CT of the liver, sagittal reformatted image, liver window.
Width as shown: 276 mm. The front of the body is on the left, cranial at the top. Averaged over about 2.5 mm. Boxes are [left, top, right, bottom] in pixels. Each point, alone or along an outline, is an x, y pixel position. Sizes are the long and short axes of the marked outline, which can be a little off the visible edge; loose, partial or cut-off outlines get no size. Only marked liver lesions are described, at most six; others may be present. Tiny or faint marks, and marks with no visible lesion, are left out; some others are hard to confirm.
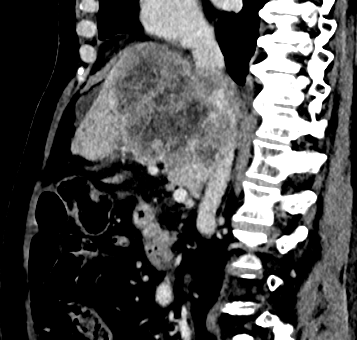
On this image: This plane shows a hypoattenuating mass mostly in the left hepatic lobe, about 108 x 80 mm. It measures about 55 HU against about 90 HU in the liver around it. Its attenuation is heterogeneous, from about 25 to 80 HU. Its edge follows 142,45 164,48 190,75 206,74 215,80 215,86 202,90 200,95 211,106 211,117 224,119 226,128 219,153 208,166 198,159 178,166 161,158 144,157 129,139 126,116 116,106 114,79 131,50.
Impression: Hypoattenuating mass mostly in the left hepatic lobe, up to 10.8 cm here.